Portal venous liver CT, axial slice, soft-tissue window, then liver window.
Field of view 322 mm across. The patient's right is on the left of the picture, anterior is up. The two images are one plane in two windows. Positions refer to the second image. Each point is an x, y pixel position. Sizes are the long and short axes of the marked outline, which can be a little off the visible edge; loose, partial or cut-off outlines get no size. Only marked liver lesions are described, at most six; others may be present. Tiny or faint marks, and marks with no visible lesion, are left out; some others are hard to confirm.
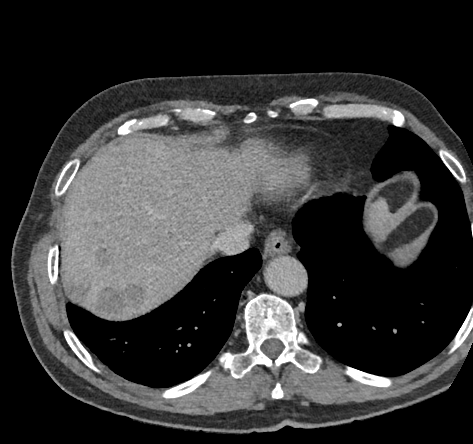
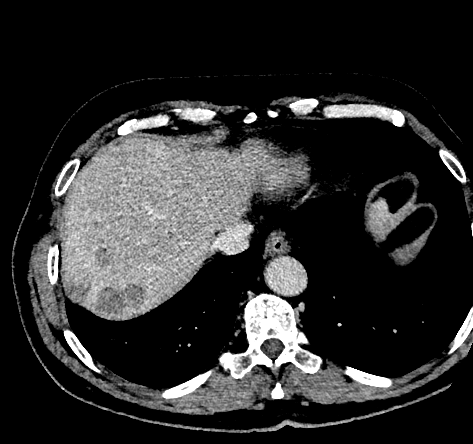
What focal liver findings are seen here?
This slice shows three marked areas, which belong to two liver lesions. (1a) Ovoid poorly enhancing, hypoattenuating part, 36 by 21 mm, in the right lobe, toward the back, at (111, 301). (1b) 17 by 14 mm round hypoattenuating, poorly enhancing part in the right hepatic lobe, toward the back, at (79, 289). (2) Hypoattenuating lesion in the right lobe, at (102, 255).
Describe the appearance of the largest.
Part 1a is hypoattenuating to the liver parenchyma by about 30 HU (60 versus 90 HU).